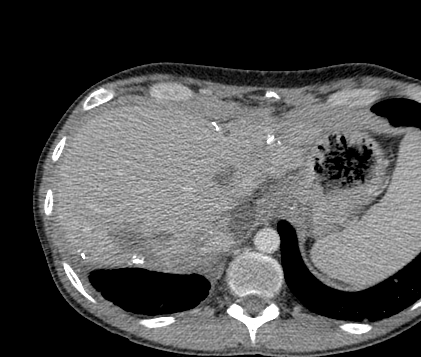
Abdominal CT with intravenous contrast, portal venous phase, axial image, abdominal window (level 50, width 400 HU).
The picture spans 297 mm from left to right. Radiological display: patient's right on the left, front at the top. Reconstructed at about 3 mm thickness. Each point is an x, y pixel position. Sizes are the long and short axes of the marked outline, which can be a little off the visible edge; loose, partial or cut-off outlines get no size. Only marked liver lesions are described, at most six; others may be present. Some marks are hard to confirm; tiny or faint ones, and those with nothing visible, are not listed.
- Findings: This slice shows two marked liver lesions. (1) Lobulated hypoattenuating, poorly enhancing mass lesion, 4.4 x 2.4 cm overall, in the liver, at (130, 239). (2) Hypoattenuating focal lesion, 1.8 x 1.3 cm, in the liver, at (223, 178).
- Appearance: Lesion 1 is hypoattenuating to the liver parenchyma by about 40 HU (45 versus 85 HU). It may consist of adjoining lesions.
- Impression: Multiple liver lesions, up to 4.4 cm here.